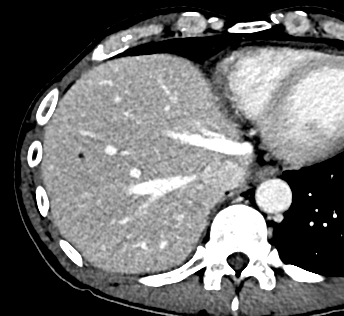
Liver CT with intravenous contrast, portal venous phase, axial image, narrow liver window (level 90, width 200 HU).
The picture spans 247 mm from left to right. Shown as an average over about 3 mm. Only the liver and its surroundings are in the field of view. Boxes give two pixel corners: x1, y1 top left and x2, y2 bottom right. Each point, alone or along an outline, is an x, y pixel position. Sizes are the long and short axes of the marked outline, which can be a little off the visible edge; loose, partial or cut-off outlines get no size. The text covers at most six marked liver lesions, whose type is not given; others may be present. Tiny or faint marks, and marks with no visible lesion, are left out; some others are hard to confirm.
{"findings": "This slice shows a hypoattenuating focal lesion in the right hepatic lobe, about 0.5 cm. At this size it is too small to characterize.", "position": "Its bounding box is x1=78 y1=152 x2=84 y2=158.", "impression": "Hypoattenuating focal lesion in the right hepatic lobe, up to 5 mm here."}